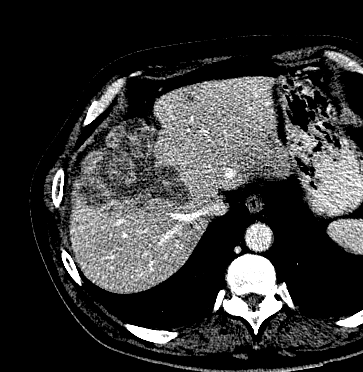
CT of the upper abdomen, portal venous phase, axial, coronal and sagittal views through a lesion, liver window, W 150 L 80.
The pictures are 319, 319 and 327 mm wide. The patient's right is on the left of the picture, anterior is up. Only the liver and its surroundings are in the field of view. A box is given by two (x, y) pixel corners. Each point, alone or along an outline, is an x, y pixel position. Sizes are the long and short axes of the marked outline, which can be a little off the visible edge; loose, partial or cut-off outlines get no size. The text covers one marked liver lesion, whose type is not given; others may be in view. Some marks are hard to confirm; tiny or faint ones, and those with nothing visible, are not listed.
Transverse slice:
Large lobulated poorly enhancing, hypoattenuating mass lesion mostly in the right hepatic lobe. It is hypoattenuating to the liver parenchyma by about 35 HU (55 versus 90 HU). It could be a cluster of lesions or two adjacent lesions that have merged. Position: (129, 172).
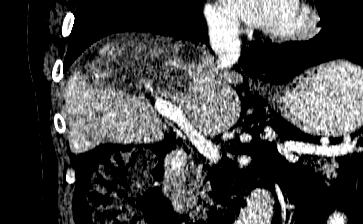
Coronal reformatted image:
112 x 55 mm overall. It lies within (77, 33)-(203, 96).
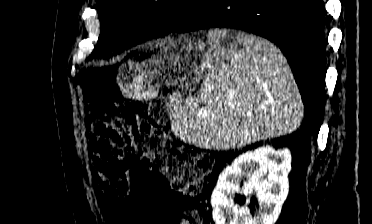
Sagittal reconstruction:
Location on the image: (177, 62).
Summary: Large lobulated poorly enhancing, hypoattenuating mass lesion mostly in the right hepatic lobe.